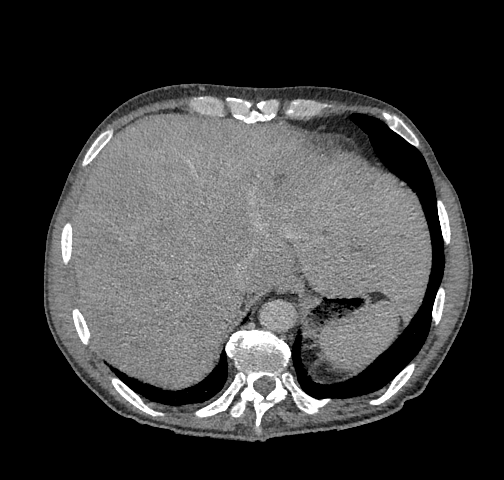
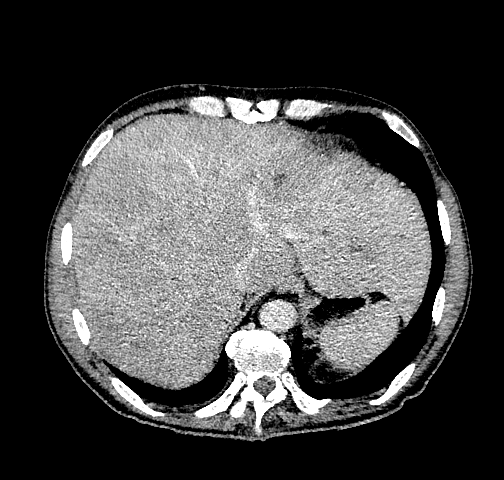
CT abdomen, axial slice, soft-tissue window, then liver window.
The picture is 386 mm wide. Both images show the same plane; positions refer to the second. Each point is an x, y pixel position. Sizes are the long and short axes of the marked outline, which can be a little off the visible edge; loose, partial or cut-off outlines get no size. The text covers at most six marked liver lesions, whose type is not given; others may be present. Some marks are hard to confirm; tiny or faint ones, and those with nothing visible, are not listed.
Findings: This slice shows at least two marked liver lesions. (1) Hypoattenuating lesion in the liver, at (163, 228). (2) Hypoattenuating lesion in the left lobe, at (359, 248). Lesion 1 measures about 45 HU against about 70 HU in the liver around it.
Summary: Multiple liver lesions.